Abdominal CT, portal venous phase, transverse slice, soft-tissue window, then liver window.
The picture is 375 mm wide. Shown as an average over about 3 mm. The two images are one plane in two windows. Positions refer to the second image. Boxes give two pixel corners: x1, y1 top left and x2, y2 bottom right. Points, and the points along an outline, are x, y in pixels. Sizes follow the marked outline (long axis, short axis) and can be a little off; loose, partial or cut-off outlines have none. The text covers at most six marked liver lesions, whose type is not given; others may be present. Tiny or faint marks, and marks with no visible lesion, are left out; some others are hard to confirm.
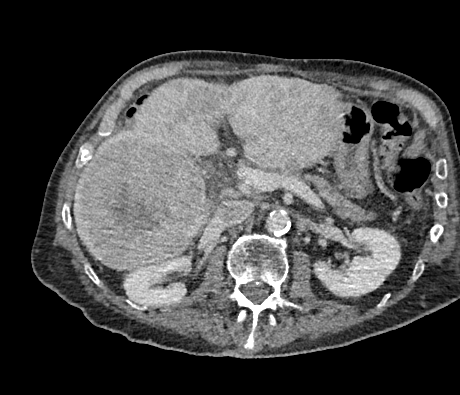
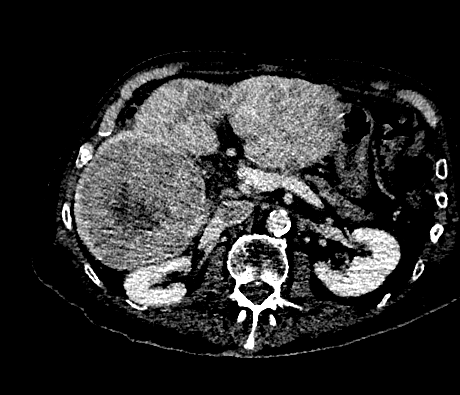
Four marked liver lesions are seen on this slice. (1) Mildly hypoattenuating mass, 10.5 x 10.0 cm, mainly in the right lobe, outline 121,137 138,137 152,144 161,144 171,148 194,170 200,181 202,209 198,221 188,238 170,251 145,254 132,250 115,240 115,246 110,256 103,257 93,244 91,229 81,212 84,180 100,150 109,142. (2) Lobulated hypoattenuating lesion in the liver, at (206, 101). (3) Hypoattenuating lesion in the left hepatic lobe, at (322, 119). (4) Hypoattenuating lesion in the left hepatic lobe, at (292, 163). Lesion 1 measures about 85 HU against about 100 HU in the liver around it. It shows heterogeneous contrast enhancement, from about 45 to 110 HU.